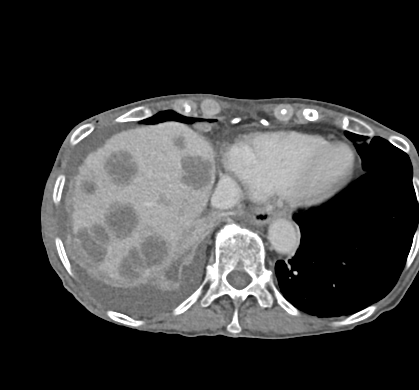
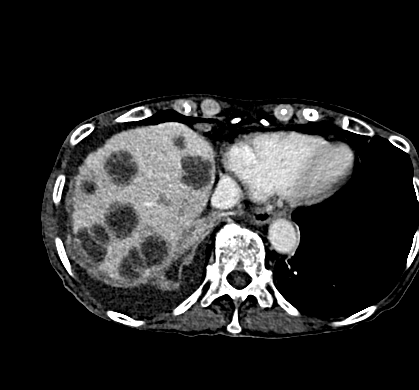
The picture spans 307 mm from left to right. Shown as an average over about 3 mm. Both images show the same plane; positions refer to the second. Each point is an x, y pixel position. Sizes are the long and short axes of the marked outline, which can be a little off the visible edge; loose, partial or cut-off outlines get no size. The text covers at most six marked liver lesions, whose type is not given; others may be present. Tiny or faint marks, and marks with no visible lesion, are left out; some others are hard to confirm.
Portal venous liver CT, transverse slice, shown in an abdominal window and a narrow liver window.
{"findings": "This slice shows at least six marked areas, which belong to at least three liver lesions. (1a) Hypoattenuating, poorly enhancing part, 5.5 x 2.8 cm overall, in the right lobe, at (121, 220). (1b) Hypoattenuating, poorly enhancing part, 4.3 x 2.6 cm, in the right liver lobe, toward the back, at (153, 251). (1c) 2.6 x 2.6 cm poorly enhancing, hypoattenuating part in the right hepatic lobe, at (120, 167). (2) Round poorly enhancing, hypoattenuating lesion, in the liver, at (197, 172). It is larger on the slices below. (1d) Hypoattenuating, poorly enhancing part in the right liver lobe, at (87, 185). (3) 1.0 x 0.9 cm rounded poorly enhancing, hypoattenuating lesion in the liver, at (179, 142).", "appearance": "Part 1a's attenuation is about 40 HU; the adjacent liver is about 100 HU. Its outline is notched, as when neighboring lesions touch.", "impression": "Multiple liver lesions, up to 5.5 cm here. All are hypoattenuating to the liver."}